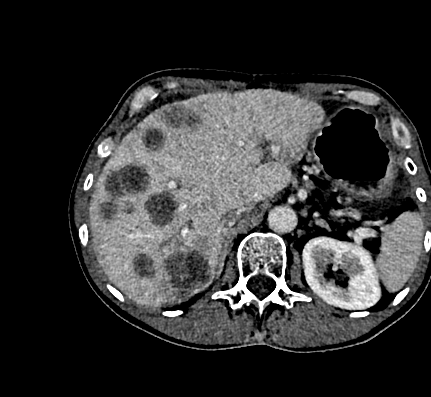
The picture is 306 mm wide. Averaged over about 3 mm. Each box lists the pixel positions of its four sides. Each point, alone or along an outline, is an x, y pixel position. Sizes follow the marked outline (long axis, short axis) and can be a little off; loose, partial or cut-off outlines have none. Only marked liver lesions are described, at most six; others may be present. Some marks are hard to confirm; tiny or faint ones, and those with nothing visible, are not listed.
Portal venous liver CT, axial slice, narrow liver window (level 80, width 150 HU).
FINDINGS: There are five marked areas on this slice; they are parts of two liver lesions. (1) Poorly enhancing, hypoattenuating mass lesion mostly in the right hepatic lobe, at (186, 271). (2a) Lobulated poorly enhancing, hypoattenuating part in the right lobe, 4.7 x 2.6 cm overall, outline (130, 164) (139, 165) (146, 169) (149, 177) (148, 186) (143, 192) (136, 194) (126, 194) (117, 198) (115, 200) (118, 206) (117, 213) (111, 219) (105, 219) (102, 217) (99, 211) (100, 205) (110, 199) (110, 195) (105, 189) (105, 179) (113, 170). (2b) Poorly enhancing, hypoattenuating part, 4.5 x 2.2 cm overall, in the liver, outline (175, 104) (183, 104) (196, 111) (201, 117) (200, 125) (194, 130) (164, 127) (163, 130) (165, 138) (162, 146) (155, 151) (148, 150) (142, 140) (142, 134) (144, 130) (149, 127) (161, 127) (162, 125) (159, 120) (160, 111). (2c) 2.6 x 2.4 cm poorly enhancing, hypoattenuating part in the right liver lobe, within left=145, top=190, right=178, bottom=226. (2d) Hypoattenuating part, 0.8 cm, in the right lobe, within left=122, top=203, right=133, bottom=213. Lesion 1's attenuation is about 45 HU; the adjacent liver is about 90 HU. It could be a cluster of lesions or two adjacent lesions that have merged.
Impression: Multiple liver lesions. All are hypoattenuating to the liver.